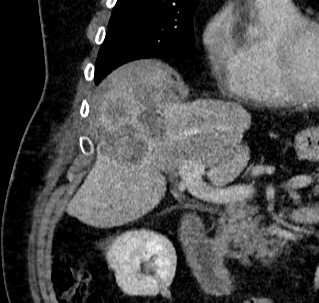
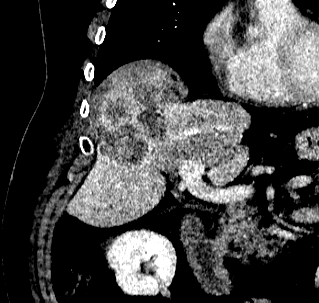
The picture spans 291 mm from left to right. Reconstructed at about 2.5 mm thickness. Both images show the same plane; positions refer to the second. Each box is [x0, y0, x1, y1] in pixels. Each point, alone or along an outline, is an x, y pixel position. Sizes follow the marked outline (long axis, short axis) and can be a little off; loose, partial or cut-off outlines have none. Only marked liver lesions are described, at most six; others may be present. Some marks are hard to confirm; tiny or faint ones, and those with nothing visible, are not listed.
CT of the upper abdomen, coronal reformat, soft-tissue window, then liver window.
A large hypoattenuating mass is seen in the right liver lobe. It measures about 45 HU against about 75 HU in the liver around it. Its outline is notched, as when neighboring lesions touch. Location on the image: (123, 142).